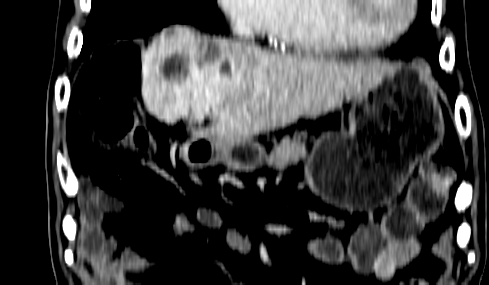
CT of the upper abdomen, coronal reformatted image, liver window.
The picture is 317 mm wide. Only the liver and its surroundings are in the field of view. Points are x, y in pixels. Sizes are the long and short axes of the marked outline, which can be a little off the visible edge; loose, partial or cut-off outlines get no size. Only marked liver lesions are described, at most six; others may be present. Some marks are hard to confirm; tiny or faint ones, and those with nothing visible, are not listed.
This plane shows two marked areas that join into one lesion outside it. (1a) Hypoattenuating part, in the liver, at (174, 69). (1b) Part, in the liver, at (245, 61). Part 1a's attenuation is about 65 HU; the adjacent liver is about 110 HU. It is heterogeneous, ranging from about 30 to 105 HU. Its outline is notched, as when neighboring lesions touch.